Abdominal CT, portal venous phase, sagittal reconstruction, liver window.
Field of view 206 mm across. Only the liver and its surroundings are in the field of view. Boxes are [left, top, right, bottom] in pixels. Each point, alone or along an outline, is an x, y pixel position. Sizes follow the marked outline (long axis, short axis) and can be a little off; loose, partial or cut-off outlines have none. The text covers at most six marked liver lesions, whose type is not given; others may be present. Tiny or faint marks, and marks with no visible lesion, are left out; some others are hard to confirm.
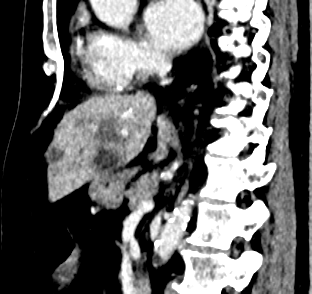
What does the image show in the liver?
Three focal liver lesions are marked on this plane. (1) Hypoattenuating lesion in the liver, at (107, 157). (2) Round poorly enhancing, hypoattenuating lesion in the left liver lobe, at (54, 154). This plane passes near its edge. (3) 7 mm hypoattenuating focal lesion in the left hepatic lobe, within [76, 118, 86, 126]. At this size, lesion 3 is too small to characterize.
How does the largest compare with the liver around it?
Lesion 1's attenuation is about 50 HU; the adjacent liver is about 95 HU. It is partially enhancing, ranging from about 20 to 80 HU.